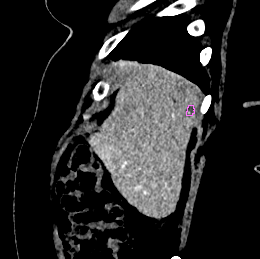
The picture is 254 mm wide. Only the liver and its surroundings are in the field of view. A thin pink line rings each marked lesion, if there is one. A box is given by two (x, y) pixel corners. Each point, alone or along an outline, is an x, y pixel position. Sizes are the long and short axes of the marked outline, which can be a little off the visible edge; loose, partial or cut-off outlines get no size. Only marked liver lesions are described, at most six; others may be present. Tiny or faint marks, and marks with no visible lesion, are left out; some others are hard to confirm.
Liver CT with intravenous contrast, portal venous phase, sagittal reformat, liver window, W 150 L 80.
On this image: This plane shows a hypoattenuating focal lesion in the right liver lobe, toward the back, about 9 x 6 mm. At this size it is too small to characterize.
Summary: Hypoattenuating focal lesion in the right liver lobe, up to 9 mm here.